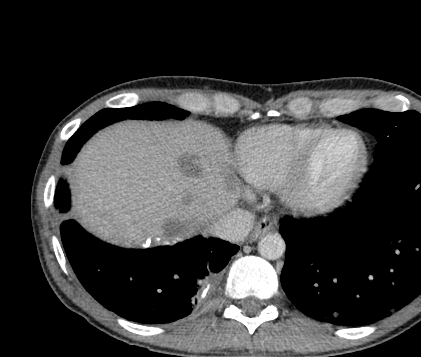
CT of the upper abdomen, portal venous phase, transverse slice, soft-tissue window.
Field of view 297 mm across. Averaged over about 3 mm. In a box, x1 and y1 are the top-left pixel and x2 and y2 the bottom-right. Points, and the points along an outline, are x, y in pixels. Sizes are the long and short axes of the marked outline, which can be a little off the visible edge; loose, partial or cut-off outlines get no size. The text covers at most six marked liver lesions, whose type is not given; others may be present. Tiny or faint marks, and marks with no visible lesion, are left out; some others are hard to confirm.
Findings: This slice shows four marked liver lesions. (1) 2.2 x 1.6 cm ovoid poorly enhancing, hypoattenuating focal lesion in the liver, abutting the liver capsule, outline 169,219 189,221 192,223 192,228 183,237 172,240 167,239 163,233 163,225. (2) Poorly enhancing, hypoattenuating focal lesion, 2.0 x 1.6 cm, in the liver, outline 184,153 192,153 198,156 202,168 202,172 199,176 187,176 178,167 177,160. (3) Hypoattenuating lesion, 0.8 cm, in the liver, outline 187,194 192,196 192,201 188,204 183,202 183,197. (4) Hypoattenuating focal lesion, in the liver, at (232, 183). This slice passes near its upper end. Lesion 3 is too small to characterize. Lesion 1 measures about 35 HU against about 85 HU in the liver around it.
IMPRESSION: Four liver lesions, the largest 2.2 cm on this slice. All are hypoattenuating to the liver.